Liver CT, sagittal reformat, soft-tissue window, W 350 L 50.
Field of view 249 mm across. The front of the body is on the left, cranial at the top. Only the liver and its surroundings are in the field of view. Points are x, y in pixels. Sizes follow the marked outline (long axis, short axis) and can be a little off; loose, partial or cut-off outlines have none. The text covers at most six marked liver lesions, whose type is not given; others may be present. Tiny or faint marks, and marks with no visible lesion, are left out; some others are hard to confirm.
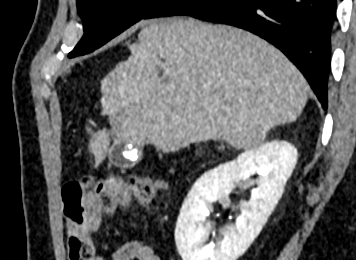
On this image: This plane shows a hypoattenuating lesion in the right lobe. It lies at (165, 79).
IMPRESSION: Hypoattenuating lesion in the right lobe on this plane.